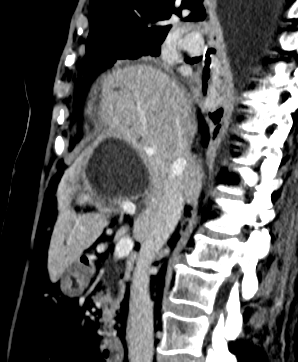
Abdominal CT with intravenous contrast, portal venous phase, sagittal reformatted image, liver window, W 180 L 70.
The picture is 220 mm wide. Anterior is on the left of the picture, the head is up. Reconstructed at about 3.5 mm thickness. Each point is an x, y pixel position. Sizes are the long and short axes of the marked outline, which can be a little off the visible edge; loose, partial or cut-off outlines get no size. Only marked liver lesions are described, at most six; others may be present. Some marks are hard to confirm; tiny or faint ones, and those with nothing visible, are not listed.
FINDINGS: Round hypoattenuating lesion mostly in the left hepatic lobe, about 52 x 45 mm. It is hypoattenuating to the liver parenchyma by about 60 HU (20 versus 80 HU). It is well circumscribed.
Impression: Round hypoattenuating lesion, 5.2 cm, mostly in the left hepatic lobe.